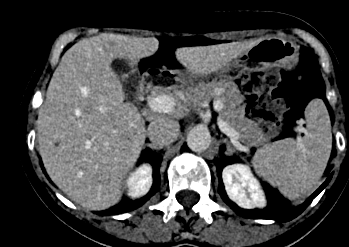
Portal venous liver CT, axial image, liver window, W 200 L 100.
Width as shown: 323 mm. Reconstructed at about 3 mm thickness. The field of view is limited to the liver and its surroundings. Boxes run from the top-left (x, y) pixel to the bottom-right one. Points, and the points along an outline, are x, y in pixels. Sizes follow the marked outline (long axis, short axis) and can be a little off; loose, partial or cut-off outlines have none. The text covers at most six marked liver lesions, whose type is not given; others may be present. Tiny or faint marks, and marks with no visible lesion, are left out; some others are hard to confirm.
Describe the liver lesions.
There is a hypoattenuating focal lesion in the right liver lobe. It is larger on the slices above.
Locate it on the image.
Location on the image: (56, 144).